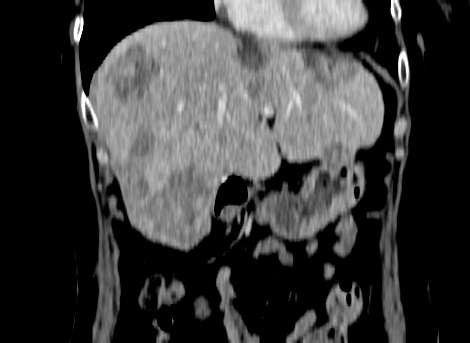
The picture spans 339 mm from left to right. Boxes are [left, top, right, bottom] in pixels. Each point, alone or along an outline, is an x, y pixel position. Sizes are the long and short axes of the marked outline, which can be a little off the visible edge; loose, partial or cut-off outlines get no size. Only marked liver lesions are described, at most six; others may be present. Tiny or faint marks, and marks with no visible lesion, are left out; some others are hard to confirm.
Abdominal CT, coronal reformatted image, liver window, W 200 L 80.
Five marked liver lesions are seen on this plane. (1) Large hypoattenuating lesion, in the liver, at (176, 212). (2) Hypoattenuating lesion, 46 x 36 mm, in the liver, outline 133,42 138,42 150,56 153,56 158,62 159,72 156,79 150,83 143,100 139,100 138,103 123,103 108,82 107,73 112,56 116,56 122,49 128,49. (3) Hypoattenuating lesion, 42 x 31 mm, in the left liver lobe, outline 306,49 337,49 338,52 342,52 343,56 353,56 358,66 357,75 354,76 352,82 343,82 342,86 339,86 338,89 322,89 319,83 316,82 311,69 306,68 304,65 303,56. (4) Lobulated hypoattenuating lesion, 46 x 25 mm overall, in the left lobe, outline 243,35 255,35 258,41 263,42 270,52 268,65 263,69 264,75 266,76 265,89 260,96 249,96 247,87 252,79 251,73 248,72 247,68 242,68 236,58 236,49. (5) 18 x 14 mm hypoattenuating lesion in the left lobe, outline 325,146 342,146 342,148 345,149 345,152 347,153 346,159 336,159 335,162 329,162 328,159 324,159 323,153. Lesion 1 is hypoattenuating to the liver parenchyma by about 20 HU (80 versus 100 HU). Its outline is notched, as when neighboring lesions touch.